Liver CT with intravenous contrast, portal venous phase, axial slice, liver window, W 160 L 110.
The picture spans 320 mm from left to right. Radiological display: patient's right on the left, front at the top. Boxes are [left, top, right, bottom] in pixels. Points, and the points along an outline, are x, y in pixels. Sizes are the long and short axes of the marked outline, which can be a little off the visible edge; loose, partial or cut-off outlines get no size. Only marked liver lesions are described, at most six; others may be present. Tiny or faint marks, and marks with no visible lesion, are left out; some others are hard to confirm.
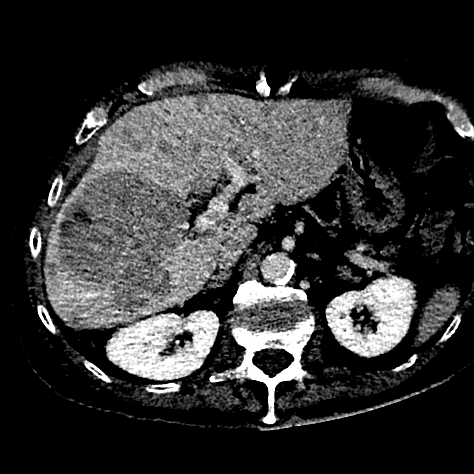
This slice shows three marked liver lesions. (1) 9.5 x 8.9 cm hypoattenuating mass in the right hepatic lobe, within [58, 171, 188, 309]. (2) Hypoattenuating lesion, 0.6 cm, in the liver, within [160, 144, 167, 151]. (3) Hypoattenuating lesion, in the right liver lobe, at (52, 267). Lesion 1's attenuation is about 95 HU; the adjacent liver is about 125 HU.